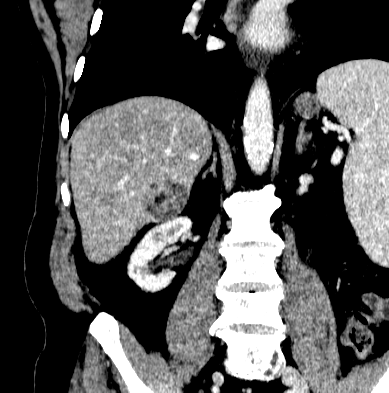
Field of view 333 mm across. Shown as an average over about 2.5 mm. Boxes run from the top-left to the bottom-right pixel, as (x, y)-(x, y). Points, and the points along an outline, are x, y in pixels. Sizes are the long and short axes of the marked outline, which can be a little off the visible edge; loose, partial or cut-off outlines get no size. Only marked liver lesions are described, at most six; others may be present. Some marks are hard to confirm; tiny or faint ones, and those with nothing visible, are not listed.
Liver CT, coronal reconstruction, narrow liver window (level 50, width 150 HU).
A hypoattenuating lesion is seen in the right hepatic lobe, subcapsular; it measures about 40 by 34 mm on this plane. It measures about 40 HU against about 75 HU in the liver around it. Its attenuation is heterogeneous, from about 5 to 65 HU. Its edge follows (168, 180) (177, 182) (178, 184) (183, 185) (186, 188) (187, 195) (185, 202) (180, 211) (173, 218) (161, 221) (153, 218) (143, 205) (143, 201) (146, 196) (151, 192) (152, 184) (161, 186).